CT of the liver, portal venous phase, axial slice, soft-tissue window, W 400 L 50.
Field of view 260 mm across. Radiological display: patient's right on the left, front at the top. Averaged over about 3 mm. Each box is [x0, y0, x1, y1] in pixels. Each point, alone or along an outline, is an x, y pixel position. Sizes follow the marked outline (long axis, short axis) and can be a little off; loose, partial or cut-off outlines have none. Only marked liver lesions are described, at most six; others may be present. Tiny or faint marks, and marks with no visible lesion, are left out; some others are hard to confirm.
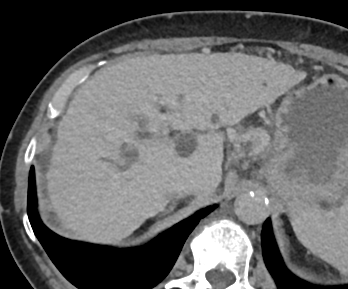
On this image: Four focal liver lesions are marked on this slice. (1) Rounded hypoattenuating lesion, 19 by 17 mm, in the liver, within [174, 133, 196, 156]. (2) Hypoattenuating focal lesion, 8 mm, in the left liver lobe, within [211, 114, 219, 123]. (3) Hypoattenuating lesion, 4 mm, in the left hepatic lobe, within [262, 82, 266, 86]. (4) Hypoattenuating lesion in the liver, at (180, 97). Lesions 2 and 3 are too small to characterize. Lesion 1 is hypoattenuating to the liver parenchyma by about 85 HU (15 versus 100 HU). It is well circumscribed.
IMPRESSION: Multiple liver lesions, up to 1.9 cm here. All are hypoattenuating to the liver.